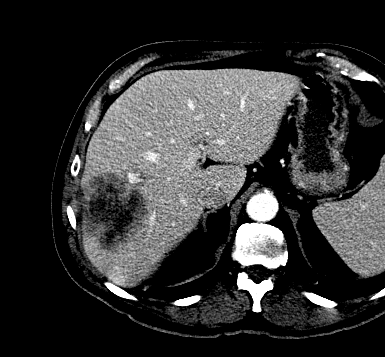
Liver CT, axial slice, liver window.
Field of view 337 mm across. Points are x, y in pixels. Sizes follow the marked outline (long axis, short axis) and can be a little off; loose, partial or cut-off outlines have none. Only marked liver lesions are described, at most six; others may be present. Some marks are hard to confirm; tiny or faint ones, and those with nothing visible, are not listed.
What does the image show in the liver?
There is a hypoattenuating mass in the right liver lobe, measuring about 68 by 58 mm.
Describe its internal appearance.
Its attenuation is about 55 HU; the adjacent liver is about 110 HU.